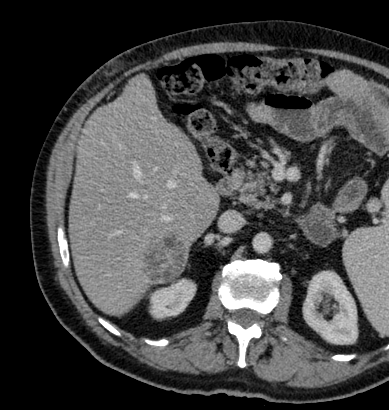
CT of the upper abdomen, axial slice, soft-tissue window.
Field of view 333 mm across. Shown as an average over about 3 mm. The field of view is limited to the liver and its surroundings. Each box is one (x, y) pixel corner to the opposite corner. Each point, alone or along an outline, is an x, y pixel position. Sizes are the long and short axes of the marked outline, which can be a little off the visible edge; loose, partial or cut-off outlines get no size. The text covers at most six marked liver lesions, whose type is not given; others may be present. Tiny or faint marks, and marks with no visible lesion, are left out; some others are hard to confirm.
- Findings: Hypoattenuating mass in the right hepatic lobe, subcapsular, about 43 by 36 mm.
- Appearance: Its attenuation is about 35 HU; the adjacent liver is about 70 HU.
- Position: 171,234 175,235 177,239 183,244 185,249 184,265 182,269 171,279 153,280 144,271 145,265 144,258 147,246 152,241.
- Impression: Hypoattenuating mass in the right hepatic lobe, up to 4.3 cm here.